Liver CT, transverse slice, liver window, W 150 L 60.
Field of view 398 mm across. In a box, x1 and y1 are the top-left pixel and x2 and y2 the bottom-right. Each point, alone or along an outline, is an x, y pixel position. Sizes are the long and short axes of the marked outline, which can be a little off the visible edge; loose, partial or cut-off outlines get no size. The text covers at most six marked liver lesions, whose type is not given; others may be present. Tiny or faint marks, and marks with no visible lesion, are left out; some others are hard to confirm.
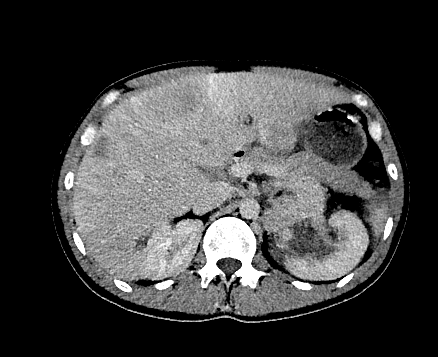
Findings: This slice shows at least two marked liver lesions. (1) 1.9 x 1.3 cm oval hypoattenuating focal lesion in the right lobe, outline 100,137 104,137 107,140 107,152 104,156 98,156 94,153 94,144. (2) Hypoattenuating lesion, 0.6 cm, in the left lobe, within x1=202 y1=140 x2=207 y2=144. Lesion 1 is hypoattenuating to the liver parenchyma by about 25 HU (55 versus 80 HU).
Summary: Multiple liver lesions in both lobes, up to 1.9 cm here.